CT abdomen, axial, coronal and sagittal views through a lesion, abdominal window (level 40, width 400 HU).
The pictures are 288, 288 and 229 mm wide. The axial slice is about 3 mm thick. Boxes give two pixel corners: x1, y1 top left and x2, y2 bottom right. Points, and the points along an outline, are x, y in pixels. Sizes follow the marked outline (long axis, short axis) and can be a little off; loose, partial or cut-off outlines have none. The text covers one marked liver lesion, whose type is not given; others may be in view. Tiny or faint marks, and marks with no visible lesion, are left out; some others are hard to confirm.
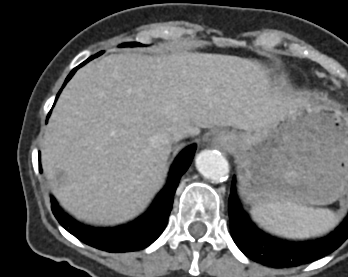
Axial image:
Hypoattenuating focal lesion in the right liver lobe. Its attenuation is about 60 HU; the adjacent liver is about 85 HU. Location on the image: (60, 178).
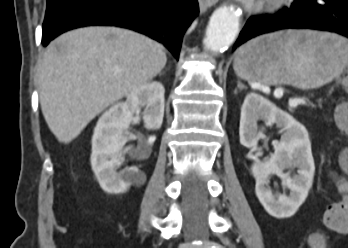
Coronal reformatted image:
Position: (60, 48).
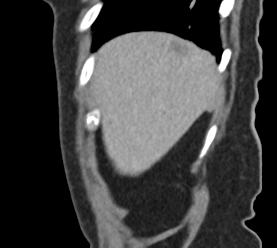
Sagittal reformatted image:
18 x 13 mm. Its outline runs through 173,40 184,43 188,47 188,52 185,56 176,56 174,53 169,50 170,42.
Conclusion: Hypoattenuating focal lesion in the right liver lobe.